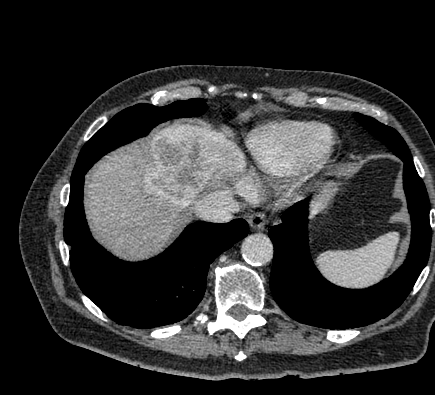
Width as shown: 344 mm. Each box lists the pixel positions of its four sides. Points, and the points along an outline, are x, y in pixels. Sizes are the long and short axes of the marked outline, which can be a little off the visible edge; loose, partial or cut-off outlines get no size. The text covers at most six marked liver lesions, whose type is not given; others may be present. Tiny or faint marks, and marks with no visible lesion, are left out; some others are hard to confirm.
Liver CT with intravenous contrast, portal venous phase, axial slice, abdominal window (level 50, width 400 HU).
There is a lesion with heterogeneous contrast enhancement in the liver, subcapsular, measuring about 80 x 60 mm. It ranges from about 50 to 140 HU. Its bounding box is left=147, top=125, right=244, bottom=203.